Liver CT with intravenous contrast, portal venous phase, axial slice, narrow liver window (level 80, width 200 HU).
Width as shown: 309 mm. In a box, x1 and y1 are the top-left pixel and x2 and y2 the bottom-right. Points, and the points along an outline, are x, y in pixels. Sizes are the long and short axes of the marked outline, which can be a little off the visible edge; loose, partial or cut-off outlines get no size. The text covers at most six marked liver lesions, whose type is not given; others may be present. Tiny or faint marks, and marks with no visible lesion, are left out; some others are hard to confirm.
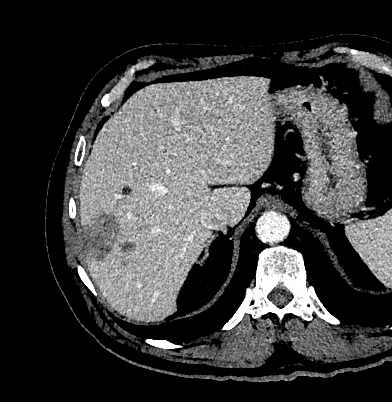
Description: This slice shows two marked liver lesions. (1) Lobulated hypoattenuating mass lesion, 44 by 38 mm overall, in the right hepatic lobe, within x1=79 y1=212 x2=133 y2=260. (2) Hypoattenuating focal lesion, 7 mm, in the right liver lobe, within x1=122 y1=187 x2=130 y2=193. Lesion 2 is too small to characterize. Lesion 1's attenuation is about 70 HU; the adjacent liver is about 110 HU. Its outline is notched, as when neighboring lesions touch.
Summary: Two liver lesions in the right lobe, the largest 4.4 cm on this slice.